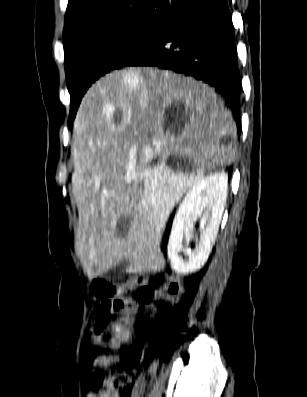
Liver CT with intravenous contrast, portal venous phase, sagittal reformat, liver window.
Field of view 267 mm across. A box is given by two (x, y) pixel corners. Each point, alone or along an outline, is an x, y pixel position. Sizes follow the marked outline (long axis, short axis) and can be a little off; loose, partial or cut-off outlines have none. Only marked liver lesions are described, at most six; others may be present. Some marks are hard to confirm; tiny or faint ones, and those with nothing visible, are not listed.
This plane shows seven marked areas, which belong to five liver lesions. (1a) Large part in the right lobe, at (180, 171). (1b) 33 by 24 mm ovoid poorly enhancing, hypoattenuating part in the right liver lobe, outline (173, 100) (183, 100) (183, 103) (187, 104) (187, 106) (192, 110) (190, 123) (188, 123) (187, 127) (184, 128) (182, 134) (178, 134) (177, 137) (175, 134) (168, 134) (168, 131) (164, 130) (163, 127) (166, 107) (168, 107) (169, 104) (172, 104). (2) Poorly enhancing, hypoattenuating lesion in the right hepatic lobe, at (122, 227). Only its margin lies in this plane. (3) Hyperattenuating lesion in the right lobe, at (133, 78). (4) Hypoattenuating, poorly enhancing focal lesion in the right lobe, toward the front, at (117, 117). (5) 11 by 10 mm round hypoattenuating lesion in the right hepatic lobe, posteriorly, outline (222, 135) (230, 135) (231, 138) (230, 144) (221, 144) (220, 138) (222, 137).